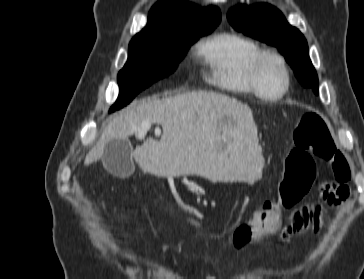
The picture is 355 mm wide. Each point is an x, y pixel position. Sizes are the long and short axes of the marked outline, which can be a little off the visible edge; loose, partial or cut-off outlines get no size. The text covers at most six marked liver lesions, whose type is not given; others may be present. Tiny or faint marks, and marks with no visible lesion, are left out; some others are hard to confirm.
CT of the liver, portal venous phase, coronal reformat, soft-tissue window, W 400 L 40.
{"findings": "This plane shows two marked liver lesions. (1) Lobulated hypoattenuating mass lesion, 40 x 20 mm overall, in the left liver lobe, at (225, 124). (2) 7 x 4 mm hypoattenuating lesion in the left liver lobe, at (195, 116).", "appearance": "Lesion 1 measures about 60 HU against about 80 HU in the liver around it. It may consist of adjoining lesions.", "impression": "Two liver lesions in the left lobe, the largest 4.0 cm on this plane."}